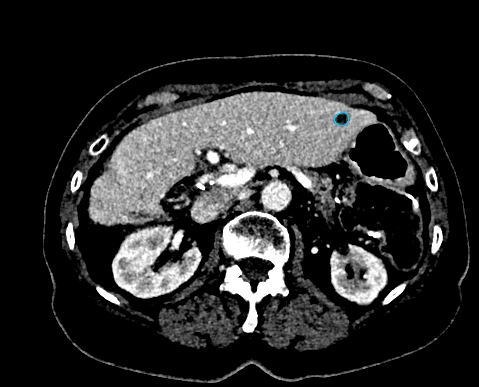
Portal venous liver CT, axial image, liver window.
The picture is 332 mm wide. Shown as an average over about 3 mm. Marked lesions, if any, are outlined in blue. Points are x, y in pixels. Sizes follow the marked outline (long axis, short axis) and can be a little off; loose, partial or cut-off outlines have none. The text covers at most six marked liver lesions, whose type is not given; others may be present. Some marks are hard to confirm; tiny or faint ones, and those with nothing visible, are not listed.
FINDINGS: This slice shows a hypoattenuating lesion in the left lobe, about 9 mm. It is too small to characterize.
Summary: Hypoattenuating lesion in the left lobe, up to 9 mm here.